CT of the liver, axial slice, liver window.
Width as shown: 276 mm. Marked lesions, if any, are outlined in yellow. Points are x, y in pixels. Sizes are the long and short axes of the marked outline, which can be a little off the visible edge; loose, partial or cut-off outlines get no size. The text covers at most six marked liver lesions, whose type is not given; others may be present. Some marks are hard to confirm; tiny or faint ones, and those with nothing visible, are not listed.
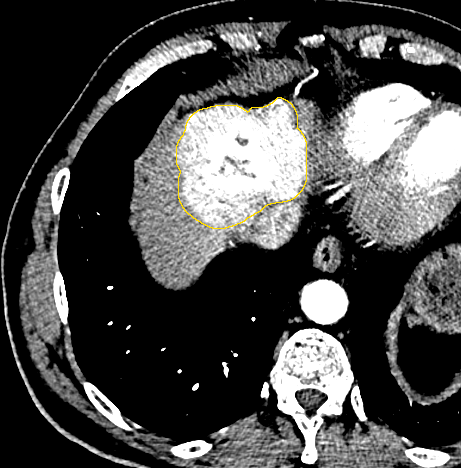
FINDINGS: A rounded hyperattenuating lesion is seen in the liver, abutting the liver capsule; it measures about 89 by 77 mm on this slice. Its attenuation is about 165 HU; the adjacent liver is about 80 HU. It is heterogeneous.
IMPRESSION: Rounded hyperattenuating lesion, 8.9 cm, in the liver.